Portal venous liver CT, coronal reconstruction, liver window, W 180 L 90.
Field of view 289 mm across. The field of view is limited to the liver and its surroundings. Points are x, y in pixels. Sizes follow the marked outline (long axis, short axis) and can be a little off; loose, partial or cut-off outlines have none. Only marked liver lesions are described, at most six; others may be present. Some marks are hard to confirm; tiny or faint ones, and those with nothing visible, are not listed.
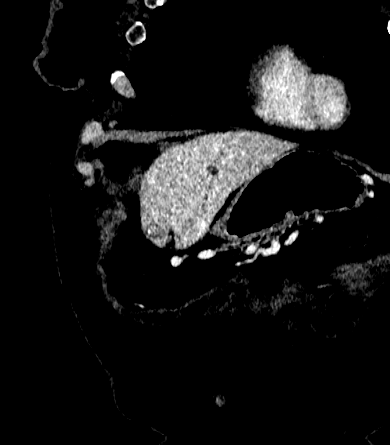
This plane shows a hypoattenuating lesion in the left lobe, about 0.8 cm. It is too small to characterize. Location on the image: (213, 170).